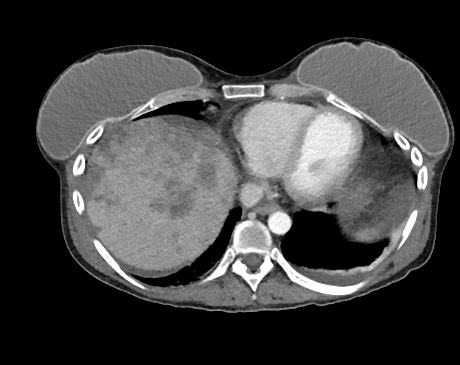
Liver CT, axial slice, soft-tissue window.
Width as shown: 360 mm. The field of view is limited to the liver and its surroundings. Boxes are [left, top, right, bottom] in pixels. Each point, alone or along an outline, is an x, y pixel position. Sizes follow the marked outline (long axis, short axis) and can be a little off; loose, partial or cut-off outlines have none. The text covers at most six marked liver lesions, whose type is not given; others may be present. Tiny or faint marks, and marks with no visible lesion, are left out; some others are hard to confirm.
- Findings: Three marked liver lesions are seen on this slice. (1) Large hypoattenuating lesion, in the liver, at (184, 146). (2) Hypoattenuating lesion in the right hepatic lobe, at (95, 176). (3) Hypoattenuating focal lesion, in the right liver lobe, at (106, 149).
- Appearance: Lesion 1 is hypoattenuating to the liver parenchyma by about 30 HU (60 versus 90 HU). It could be a cluster of lesions or two adjacent lesions that have merged.
- Impression: Three liver lesions on this slice. All are hypoattenuating to the liver.